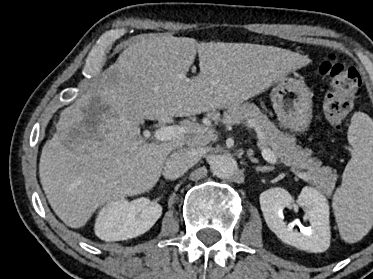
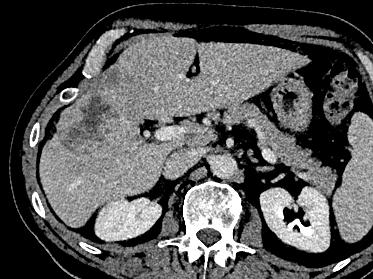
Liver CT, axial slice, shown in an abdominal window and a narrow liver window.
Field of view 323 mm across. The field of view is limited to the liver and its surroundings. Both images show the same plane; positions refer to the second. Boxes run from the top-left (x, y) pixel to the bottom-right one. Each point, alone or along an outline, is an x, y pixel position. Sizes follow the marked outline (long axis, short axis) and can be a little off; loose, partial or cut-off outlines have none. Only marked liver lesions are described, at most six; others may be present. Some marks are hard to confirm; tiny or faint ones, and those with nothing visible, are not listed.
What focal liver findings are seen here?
This slice shows a hypoattenuating lesion in the right hepatic lobe, about 82 by 37 mm overall.
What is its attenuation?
It is hypoattenuating to the liver parenchyma by about 30 HU (55 versus 85 HU). It may consist of adjoining lesions.
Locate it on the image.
Its outline runs through 110,69 117,70 119,74 119,81 114,86 104,88 99,92 99,94 117,111 117,126 104,142 92,147 86,153 74,153 61,143 59,133 65,130 79,118 80,106 92,93 90,89 91,84 97,77.